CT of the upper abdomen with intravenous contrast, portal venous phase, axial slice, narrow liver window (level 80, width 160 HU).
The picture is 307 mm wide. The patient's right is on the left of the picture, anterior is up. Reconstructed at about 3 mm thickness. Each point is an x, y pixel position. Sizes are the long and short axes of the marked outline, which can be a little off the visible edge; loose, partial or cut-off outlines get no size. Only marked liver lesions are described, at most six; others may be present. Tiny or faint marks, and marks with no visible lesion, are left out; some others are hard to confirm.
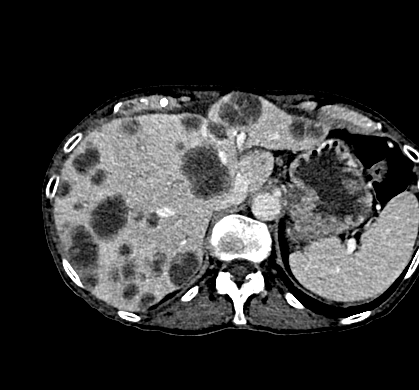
FINDINGS: There are 12 marked areas on this slice; they are parts of eight liver lesions. (1a) Poorly enhancing, hypoattenuating part in the right lobe, 74 by 34 mm overall, at (109, 217). (2) 43 by 35 mm hypoattenuating, poorly enhancing mass lesion in the liver, at (208, 177). (3) 44 by 26 mm poorly enhancing, hypoattenuating mass lesion in the left hepatic lobe, at (242, 110). (1b) Hypoattenuating part, 50 by 23 mm overall, in the right lobe, toward the back, at (126, 276). (1c) Lobulated hypoattenuating, poorly enhancing part mostly in the right hepatic lobe, 40 by 25 mm overall, at (184, 267). (1d) Hypoattenuating part, 29 by 20 mm, in the right lobe, at (86, 162). Part 1a measures about 40 HU against about 100 HU in the liver around it. It may consist of adjoining lesions.
Conclusion: Multiple liver lesions in both lobes, up to 7.4 cm here. All are hypoattenuating to the liver.